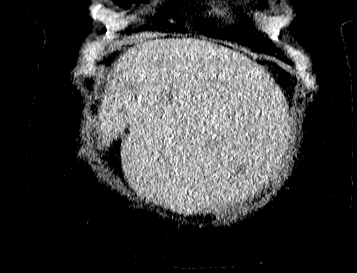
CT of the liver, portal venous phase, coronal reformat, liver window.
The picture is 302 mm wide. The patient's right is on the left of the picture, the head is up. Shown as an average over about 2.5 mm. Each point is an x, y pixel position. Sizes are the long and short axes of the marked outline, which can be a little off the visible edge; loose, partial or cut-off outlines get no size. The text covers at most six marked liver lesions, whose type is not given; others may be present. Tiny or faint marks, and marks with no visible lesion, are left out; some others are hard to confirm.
Findings: At least four marked liver lesions are seen on this plane. (1) Hypoattenuating lesion, in the liver, at (129, 86). This plane passes near its edge. (2) Hypoattenuating focal lesion, 0.9 x 0.7 cm, in the liver, at (240, 170). (3) Hypoattenuating lesion, in the liver, at (209, 143). Only its margin lies in this plane. (4) Hypoattenuating lesion, in the liver, at (169, 94). Lesion 2 is too small to characterize. Lesion 1 measures about 65 HU against about 95 HU in the liver around it.
Summary: Multiple liver lesions. All are hypoattenuating to the liver.